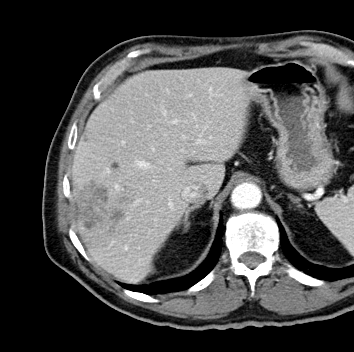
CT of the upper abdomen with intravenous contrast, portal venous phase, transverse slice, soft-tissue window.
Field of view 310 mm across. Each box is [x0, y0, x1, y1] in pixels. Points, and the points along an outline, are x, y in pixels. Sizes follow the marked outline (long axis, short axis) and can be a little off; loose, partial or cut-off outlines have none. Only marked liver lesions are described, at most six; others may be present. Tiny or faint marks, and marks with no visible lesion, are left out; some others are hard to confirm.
- Findings: This slice shows at least three marked liver lesions. (1) Hypoattenuating mass in the right hepatic lobe, at (91, 207). (2) Hypoattenuating lesion, 7 mm, in the right liver lobe, outline 114,162 117,163 118,165 116,168 113,168 111,166. (3) 3 mm hypoattenuating lesion in the right hepatic lobe, within [84, 138, 87, 140]. Lesions 2 and 3 are too small to characterize.
- Appearance: Lesion 1 measures about 75 HU against about 110 HU in the liver around it.
- Impression: Multiple liver lesions in the right lobe. All are hypoattenuating to the liver.